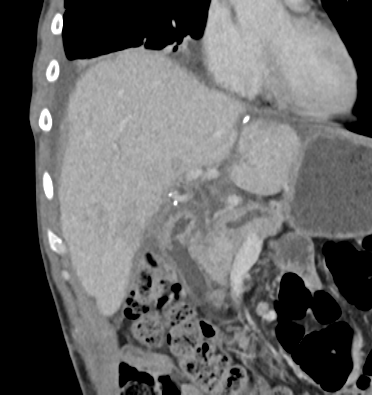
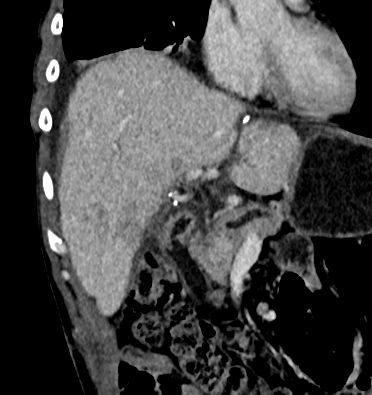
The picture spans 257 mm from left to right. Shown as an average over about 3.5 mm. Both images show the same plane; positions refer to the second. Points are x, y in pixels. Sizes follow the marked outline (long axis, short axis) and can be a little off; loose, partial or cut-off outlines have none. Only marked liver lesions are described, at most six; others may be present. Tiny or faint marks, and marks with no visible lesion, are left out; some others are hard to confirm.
Portal venous CT of the liver, coronal reformatted image, shown in an abdominal window and a narrow liver window.
- Findings: There is a hypoattenuating lesion in the left hepatic lobe.
- Position: It lies at (267, 126).
- Impression: Hypoattenuating lesion in the left hepatic lobe.